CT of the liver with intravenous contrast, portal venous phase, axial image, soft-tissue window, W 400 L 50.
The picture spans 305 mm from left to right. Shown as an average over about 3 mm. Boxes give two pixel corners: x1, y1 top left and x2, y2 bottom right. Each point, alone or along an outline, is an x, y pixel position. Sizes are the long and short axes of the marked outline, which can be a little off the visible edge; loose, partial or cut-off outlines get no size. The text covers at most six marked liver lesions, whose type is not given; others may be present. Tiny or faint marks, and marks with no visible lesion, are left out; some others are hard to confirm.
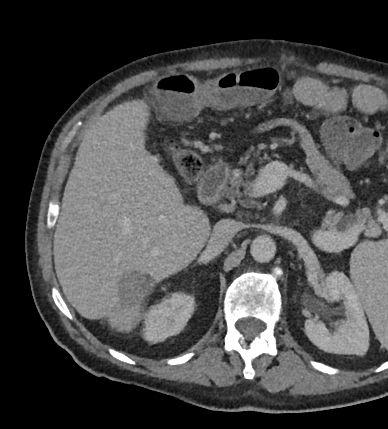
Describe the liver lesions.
There is an oval poorly enhancing, hypoattenuating mass lesion in the right liver lobe, toward the back, measuring about 34 x 26 mm.
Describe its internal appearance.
It is hypoattenuating to the liver parenchyma by about 40 HU (35 versus 75 HU).
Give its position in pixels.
It lies within x1=117 y1=270 x2=153 y2=308.